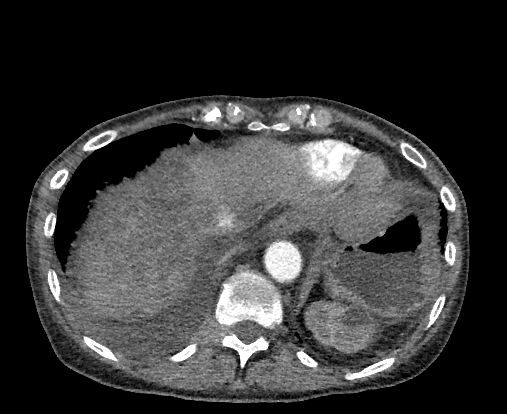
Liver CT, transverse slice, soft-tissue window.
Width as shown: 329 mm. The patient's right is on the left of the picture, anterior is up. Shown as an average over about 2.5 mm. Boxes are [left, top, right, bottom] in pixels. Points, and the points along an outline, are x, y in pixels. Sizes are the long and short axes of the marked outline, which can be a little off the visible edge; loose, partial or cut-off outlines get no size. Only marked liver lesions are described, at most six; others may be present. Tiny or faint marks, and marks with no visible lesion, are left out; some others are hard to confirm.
On this image: A mass is seen in the liver. This slice passes near its upper end. It may consist of adjoining lesions. Position: (179, 197).
Summary: Mass in the liver.